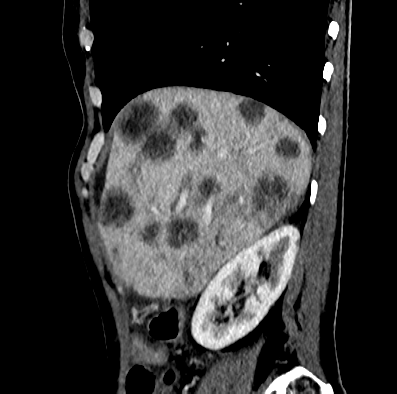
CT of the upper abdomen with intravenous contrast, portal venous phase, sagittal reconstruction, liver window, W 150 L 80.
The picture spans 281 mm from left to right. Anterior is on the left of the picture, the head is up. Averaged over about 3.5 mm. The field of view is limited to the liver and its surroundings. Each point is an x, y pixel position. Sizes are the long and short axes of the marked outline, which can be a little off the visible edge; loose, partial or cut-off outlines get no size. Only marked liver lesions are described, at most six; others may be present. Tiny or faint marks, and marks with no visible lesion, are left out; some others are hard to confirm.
- Findings: This plane shows seven marked areas, which belong to three liver lesions. (1) Lobulated hypoattenuating lesion, 6.4 x 4.3 cm overall, in the liver, at (155, 135). (2a) 3.4 x 3.0 cm round hypoattenuating, poorly enhancing part in the right hepatic lobe, toward the back, at (271, 197). (3a) Hypoattenuating part, 4.2 x 2.2 cm, mostly in the right hepatic lobe, at (179, 231). (3b) Poorly enhancing, hypoattenuating part, 3.1 x 2.5 cm, in the liver, at (117, 209). (2b) Round poorly enhancing, hypoattenuating part, 2.0 x 1.8 cm, in the right hepatic lobe, posteriorly, subcapsular, at (252, 110). (3c) Hypoattenuating, poorly enhancing part in the right liver lobe, at (209, 187).
- Appearance: Lesion 1 is hypoattenuating to the liver parenchyma by about 50 HU (45 versus 95 HU). It is partially enhancing, ranging from about 25 to 75 HU. Its outline is notched, as when neighboring lesions touch.
- Impression: Multiple liver lesions, up to 6.4 cm here. All are hypoattenuating to the liver.